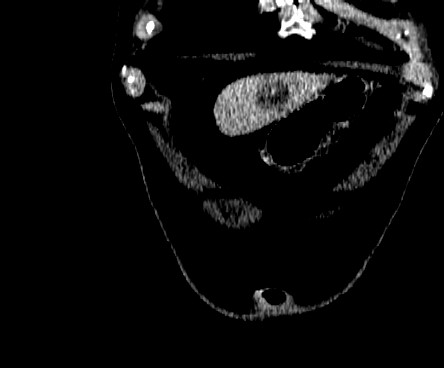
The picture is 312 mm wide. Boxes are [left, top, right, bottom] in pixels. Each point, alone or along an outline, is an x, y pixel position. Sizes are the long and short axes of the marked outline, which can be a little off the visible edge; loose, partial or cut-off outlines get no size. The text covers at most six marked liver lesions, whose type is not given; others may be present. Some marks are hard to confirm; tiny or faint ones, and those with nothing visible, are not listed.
Liver CT, portal venous phase, coronal reconstruction, liver window, W 160 L 100.
- Findings: This plane shows a hypoattenuating lesion in the left hepatic lobe, about 2.5 x 2.4 cm.
- Appearance: Its attenuation is about 65 HU; the adjacent liver is about 110 HU. It is partially enhancing, ranging from about 30 to 95 HU.
- Position: Its bounding box is [256, 77, 289, 110].
- Impression: Hypoattenuating lesion in the left hepatic lobe, 2.5 cm on this plane.